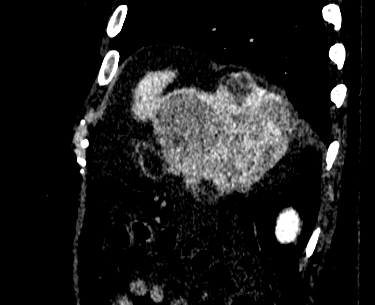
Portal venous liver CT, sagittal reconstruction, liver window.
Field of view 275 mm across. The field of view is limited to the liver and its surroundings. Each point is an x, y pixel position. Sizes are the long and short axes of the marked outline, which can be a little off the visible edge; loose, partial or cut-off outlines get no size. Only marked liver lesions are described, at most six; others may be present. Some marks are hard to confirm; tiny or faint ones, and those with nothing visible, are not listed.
FINDINGS: This plane shows at least four marked areas, which belong to at least three liver lesions. (1) Hypoattenuating lesion, 53 x 51 mm, in the right lobe, at (188, 125). (2a) Round poorly enhancing, hypoattenuating part in the right lobe, at (238, 85). Only its margin lies in this plane. (3) 17 x 14 mm poorly enhancing, hypoattenuating focal lesion in the right liver lobe, at (206, 188). (2b) Part in the right hepatic lobe, at (237, 119). This plane passes near its edge. Lesion 1 measures about 85 HU against about 105 HU in the liver around it.
Impression: Multiple liver lesions in the right lobe, up to 5.3 cm here.